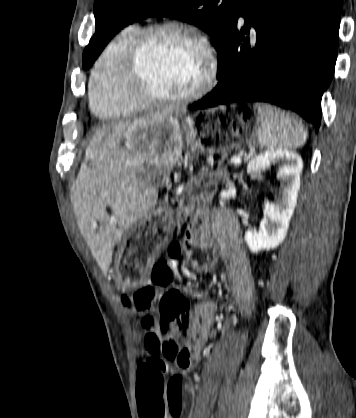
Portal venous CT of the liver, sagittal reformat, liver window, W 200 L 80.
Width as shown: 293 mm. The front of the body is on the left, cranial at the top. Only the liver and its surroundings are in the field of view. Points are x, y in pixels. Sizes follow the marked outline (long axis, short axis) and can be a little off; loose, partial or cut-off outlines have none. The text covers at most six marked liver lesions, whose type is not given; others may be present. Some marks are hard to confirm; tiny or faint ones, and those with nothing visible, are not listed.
A lobulated hypoattenuating mass lesion is seen in the left lobe. Its attenuation is about 70 HU; the adjacent liver is about 90 HU. It could be a cluster of lesions or two adjacent lesions that have merged. Location on the image: (155, 140).